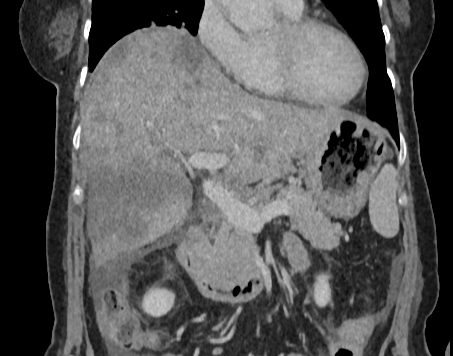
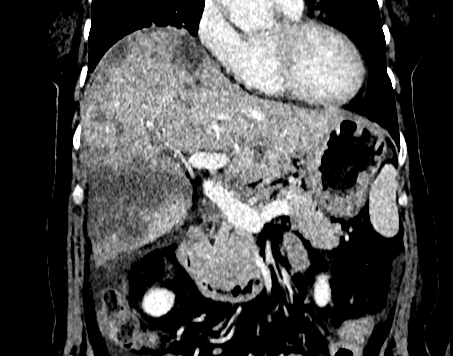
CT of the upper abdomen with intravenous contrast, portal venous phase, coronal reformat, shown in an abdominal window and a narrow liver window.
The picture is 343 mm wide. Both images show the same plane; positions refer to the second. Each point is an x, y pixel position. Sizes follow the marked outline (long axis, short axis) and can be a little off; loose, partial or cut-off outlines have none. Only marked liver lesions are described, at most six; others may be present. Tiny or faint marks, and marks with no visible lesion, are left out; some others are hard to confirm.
{"findings": "This plane shows at least four marked areas, which belong to at least two liver lesions. (1a) Hypoattenuating, poorly enhancing part, 80 x 68 mm overall, in the right lobe, at (119, 198). (1b) Large poorly enhancing, hypoattenuating part, in the liver, subcapsular, at (182, 53). (1c) Mildly hypoattenuating part, in the right liver lobe, at (97, 92). (2) Hypoattenuating focal lesion, 9 x 6 mm, in the liver, at (259, 153).", "appearance": "Part 1a's attenuation is about 40 HU; the adjacent liver is about 70 HU. It could be a cluster of lesions or two adjacent lesions that have merged.", "impression": "Multiple liver lesions. All are hypoattenuating to the liver."}